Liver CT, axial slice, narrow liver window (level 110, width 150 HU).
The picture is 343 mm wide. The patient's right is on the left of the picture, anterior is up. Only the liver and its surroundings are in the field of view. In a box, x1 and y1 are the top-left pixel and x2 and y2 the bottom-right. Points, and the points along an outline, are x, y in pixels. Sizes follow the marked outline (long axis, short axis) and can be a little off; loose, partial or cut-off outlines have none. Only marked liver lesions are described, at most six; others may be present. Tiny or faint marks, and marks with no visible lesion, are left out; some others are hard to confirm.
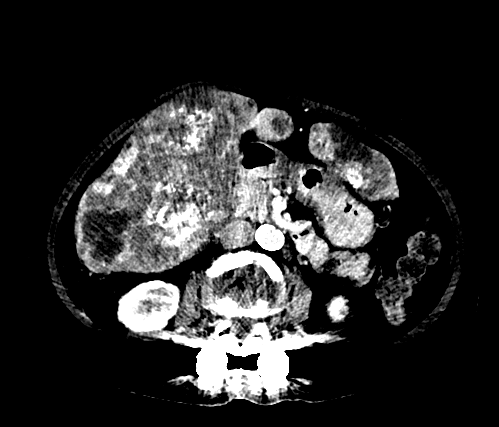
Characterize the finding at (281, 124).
Rounded hypoattenuating lesion in the left lobe, subcapsular, about 15 x 14 mm. It measures about 80 HU against about 145 HU in the liver around it.
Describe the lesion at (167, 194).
Heterogeneous lesion in the liver, about 146 x 85 mm. Its attenuation is heterogeneous, from about 50 to 190 HU. A markedly hyperattenuating focus of over 300 HU lies within it at (183, 217).
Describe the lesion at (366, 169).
Heterogeneous lesion in the left lobe. It is heterogeneous, ranging from about 35 to 175 HU.